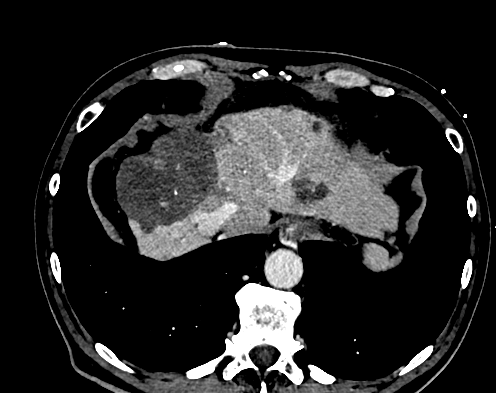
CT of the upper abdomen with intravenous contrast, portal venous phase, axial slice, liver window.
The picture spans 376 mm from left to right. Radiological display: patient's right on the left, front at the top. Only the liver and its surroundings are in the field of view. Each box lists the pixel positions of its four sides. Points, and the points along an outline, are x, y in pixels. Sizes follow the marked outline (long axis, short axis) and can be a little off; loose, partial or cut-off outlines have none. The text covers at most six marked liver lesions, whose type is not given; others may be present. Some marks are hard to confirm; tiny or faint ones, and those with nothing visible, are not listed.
{"findings": "Three marked liver lesions are seen on this slice. (1) Large poorly enhancing, hypoattenuating mass in the liver, at (160, 192). (2) Hypoattenuating lesion, 30 x 22 mm, in the left lobe, within left=291, top=172, right=328, bottom=204. (3) Oval hypoattenuating lesion, 11 x 8 mm, in the left liver lobe, within left=310, top=118, right=320, bottom=131.", "appearance": "Lesion 1 measures about 50 HU against about 105 HU in the liver around it.", "impression": "Multiple liver lesions. All are hypoattenuating to the liver."}